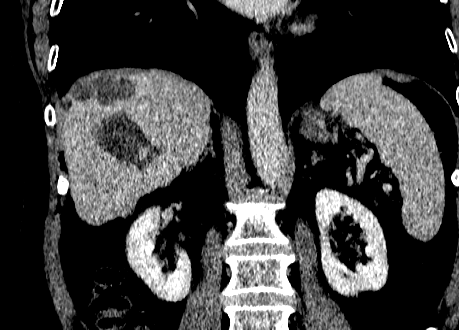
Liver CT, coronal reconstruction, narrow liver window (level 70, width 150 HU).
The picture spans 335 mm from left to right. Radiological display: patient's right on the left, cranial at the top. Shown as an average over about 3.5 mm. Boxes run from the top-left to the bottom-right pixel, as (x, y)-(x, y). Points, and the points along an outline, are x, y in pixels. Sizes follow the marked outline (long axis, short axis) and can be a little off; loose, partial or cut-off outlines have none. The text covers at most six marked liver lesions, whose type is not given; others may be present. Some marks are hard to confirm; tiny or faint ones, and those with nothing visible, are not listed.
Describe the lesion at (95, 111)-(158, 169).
Hypoattenuating lesion in the right hepatic lobe, about 4.8 x 3.4 cm. Its attenuation is about 30 HU; the adjacent liver is about 85 HU.
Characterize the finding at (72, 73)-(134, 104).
Hypoattenuating lesion in the right liver lobe, subcapsular, about 4.6 x 2.4 cm. It is hypoattenuating to the liver parenchyma by about 45 HU (40 versus 85 HU).